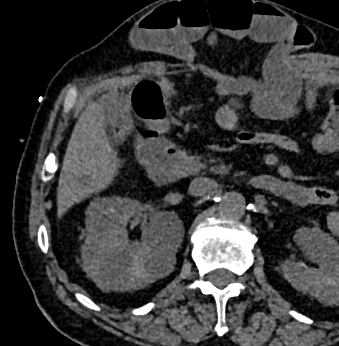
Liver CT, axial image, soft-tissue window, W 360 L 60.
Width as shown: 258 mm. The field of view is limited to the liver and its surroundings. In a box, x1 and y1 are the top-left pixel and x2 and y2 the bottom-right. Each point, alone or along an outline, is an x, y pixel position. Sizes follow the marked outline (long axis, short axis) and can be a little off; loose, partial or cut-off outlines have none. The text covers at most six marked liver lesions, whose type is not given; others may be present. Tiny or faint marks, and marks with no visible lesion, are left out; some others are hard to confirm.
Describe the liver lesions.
This slice shows a lesion in the right hepatic lobe, about 10 by 9 mm.
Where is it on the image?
Outline: 82,175 87,175 89,177 89,183 86,186 81,185 78,181 78,178.